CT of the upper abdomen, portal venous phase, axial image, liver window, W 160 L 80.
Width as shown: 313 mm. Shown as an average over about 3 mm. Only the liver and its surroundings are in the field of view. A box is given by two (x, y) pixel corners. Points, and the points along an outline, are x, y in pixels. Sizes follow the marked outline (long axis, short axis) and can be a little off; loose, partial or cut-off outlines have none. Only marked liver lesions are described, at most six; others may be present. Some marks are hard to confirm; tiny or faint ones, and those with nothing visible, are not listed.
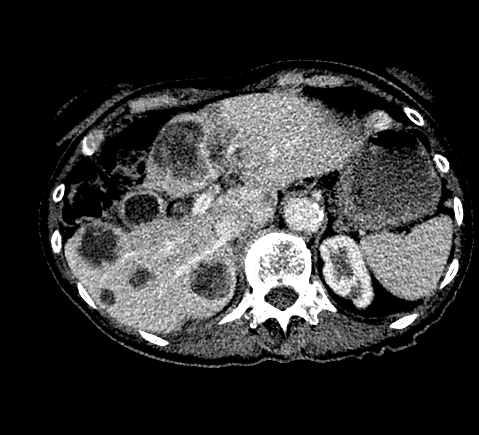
This slice shows five marked liver lesions. (1) 5.8 x 4.2 cm hypoattenuating mass lesion in the liver, outline (176, 120) (197, 121) (208, 132) (230, 128) (236, 132) (234, 142) (225, 151) (223, 157) (216, 161) (208, 160) (206, 173) (195, 180) (183, 181) (176, 179) (161, 172) (153, 161) (153, 147) (159, 134) (166, 125). (2) Rounded hypoattenuating lesion, 2.9 x 2.7 cm, in the right lobe, outline (95, 225) (100, 225) (110, 229) (117, 237) (118, 247) (118, 255) (116, 259) (98, 267) (91, 266) (78, 253) (81, 234) (87, 227). (3) 2.8 x 2.6 cm rounded poorly enhancing, hypoattenuating lesion mostly in the right hepatic lobe, outline (212, 261) (223, 263) (230, 276) (229, 290) (227, 294) (220, 298) (207, 298) (199, 295) (193, 291) (190, 286) (190, 276) (192, 271) (200, 263). (4) 1.6 x 1.4 cm round poorly enhancing, hypoattenuating lesion in the right liver lobe, posteriorly, outline (136, 267) (144, 268) (152, 275) (152, 278) (144, 286) (139, 288) (135, 288) (129, 283) (129, 274). (5) 1.1 x 1.0 cm rounded hypoattenuating focal lesion in the right lobe, toward the back, outline (103, 290) (109, 290) (113, 293) (114, 302) (112, 304) (107, 305) (100, 300) (100, 294). Lesion 1 measures about 50 HU against about 95 HU in the liver around it. It enhances only in part, measuring from about 25 to 95 HU.